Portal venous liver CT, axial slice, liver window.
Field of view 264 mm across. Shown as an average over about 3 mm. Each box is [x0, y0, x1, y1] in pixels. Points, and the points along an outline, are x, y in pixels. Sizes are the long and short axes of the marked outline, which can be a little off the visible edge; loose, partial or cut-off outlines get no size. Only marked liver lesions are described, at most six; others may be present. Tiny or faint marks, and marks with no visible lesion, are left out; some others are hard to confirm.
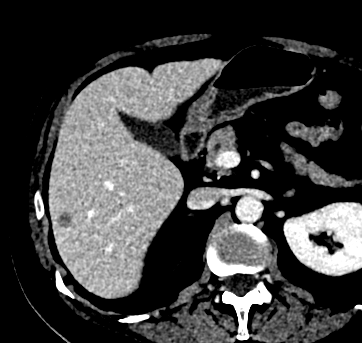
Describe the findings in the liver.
Hypoattenuating lesion in the right liver lobe, about 11 x 11 mm.
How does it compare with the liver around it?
Its attenuation is about 65 HU; the adjacent liver is about 105 HU.
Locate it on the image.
Position: [57, 212, 71, 226].